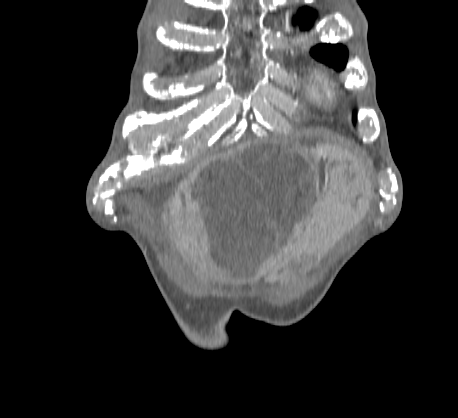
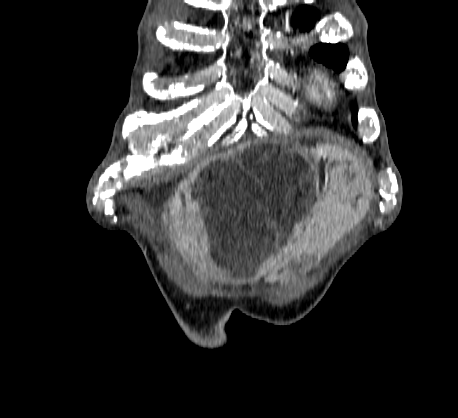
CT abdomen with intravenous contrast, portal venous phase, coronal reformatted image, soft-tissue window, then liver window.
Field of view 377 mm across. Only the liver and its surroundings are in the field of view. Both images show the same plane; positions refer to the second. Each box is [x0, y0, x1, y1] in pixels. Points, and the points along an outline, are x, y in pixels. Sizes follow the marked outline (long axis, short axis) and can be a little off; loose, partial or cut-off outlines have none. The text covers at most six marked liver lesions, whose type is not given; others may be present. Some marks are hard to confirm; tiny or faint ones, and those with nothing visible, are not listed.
- Findings: A large hypoattenuating mass is seen in the left hepatic lobe.
- Appearance: Its attenuation is about 30 HU; the adjacent liver is about 85 HU.
- Position: (251, 203).
- Impression: Large hypoattenuating mass in the left hepatic lobe on this plane.